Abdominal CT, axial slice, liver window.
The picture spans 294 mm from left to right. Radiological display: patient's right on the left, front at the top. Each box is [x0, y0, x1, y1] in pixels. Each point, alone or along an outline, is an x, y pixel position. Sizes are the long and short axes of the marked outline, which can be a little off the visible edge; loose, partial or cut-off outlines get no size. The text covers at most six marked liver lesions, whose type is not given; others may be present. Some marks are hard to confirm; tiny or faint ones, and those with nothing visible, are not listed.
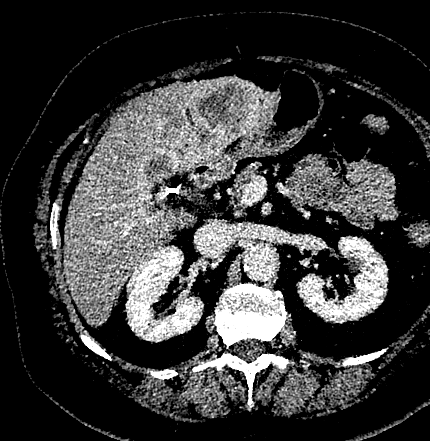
Findings: Two marked liver lesions are seen on this slice. (1) 4.9 x 3.5 cm hypoattenuating lesion in the left liver lobe, outline 231,80 242,83 247,91 246,114 241,124 240,130 236,134 228,134 224,131 217,130 214,132 211,140 203,143 200,141 199,134 206,125 198,113 197,103 199,99 206,93. (2) Hypoattenuating lesion, 1.9 x 1.7 cm, in the liver, outline 159,156 166,158 170,168 170,173 163,180 155,182 147,175 146,168 151,159. Lesion 1 is hypoattenuating to the liver parenchyma by about 30 HU (40 versus 70 HU).
Conclusion: Two liver lesions, the largest 4.9 cm on this slice.